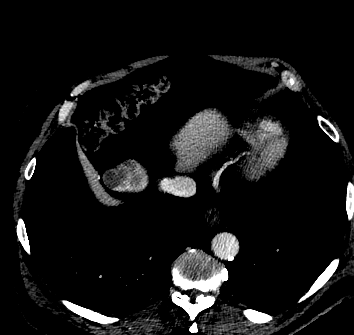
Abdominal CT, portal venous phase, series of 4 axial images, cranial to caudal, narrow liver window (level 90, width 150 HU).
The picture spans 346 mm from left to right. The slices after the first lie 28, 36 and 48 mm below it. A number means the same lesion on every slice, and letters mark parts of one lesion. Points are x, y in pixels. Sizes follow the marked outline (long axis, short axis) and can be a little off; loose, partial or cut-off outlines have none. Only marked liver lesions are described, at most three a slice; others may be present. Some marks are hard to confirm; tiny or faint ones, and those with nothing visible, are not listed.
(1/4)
(1) There is a hypoattenuating lesion in the liver, subcapsular. It is larger on the slices below. It is hypoattenuating to the liver parenchyma by about 30 HU (65 versus 95 HU). Position: (116, 178).
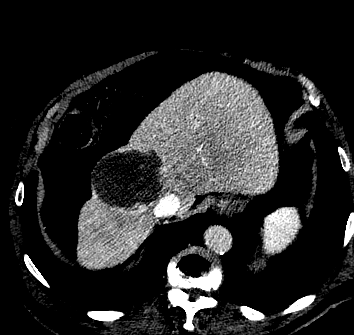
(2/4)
(1) A hypoattenuating lesion is seen in the liver, abutting the liver capsule; it measures about 7.2 x 5.7 cm on this slice. It measures about 20 HU against about 95 HU in the liver around it.
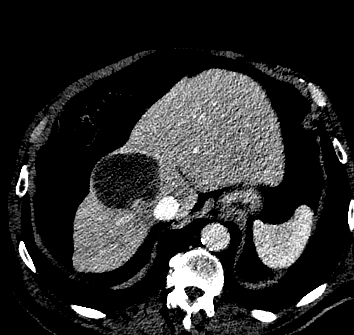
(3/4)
(1) A hypoattenuating mass is seen in the liver, subcapsular; it measures about 6.8 x 5.5 cm on this slice. Its attenuation is about 25 HU; the adjacent liver is about 95 HU.
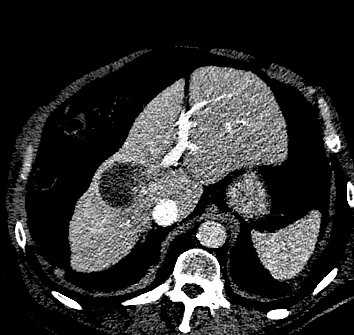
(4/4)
(1) Hypoattenuating mass lesion in the liver, about 5.3 x 4.4 cm. Its attenuation is about 40 HU; the adjacent liver is about 100 HU. It is well defined.
Impression: The scan holds one marked liver lesion.